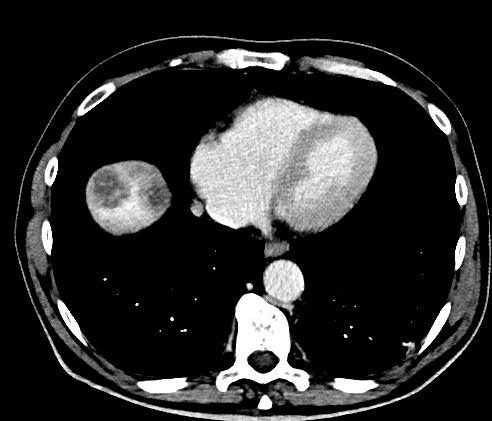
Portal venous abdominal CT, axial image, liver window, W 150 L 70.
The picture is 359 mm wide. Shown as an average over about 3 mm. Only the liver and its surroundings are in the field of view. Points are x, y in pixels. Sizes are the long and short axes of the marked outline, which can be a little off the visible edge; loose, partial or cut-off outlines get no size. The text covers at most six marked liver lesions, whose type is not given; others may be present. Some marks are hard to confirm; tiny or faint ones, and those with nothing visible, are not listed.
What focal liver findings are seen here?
Large hypoattenuating lesion mostly in the right hepatic lobe. This slice passes near its upper end.
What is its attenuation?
Its attenuation is about 75 HU; the adjacent liver is about 110 HU. It shows heterogeneous contrast enhancement, from about 45 to 110 HU.
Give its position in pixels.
Position: (112, 185).